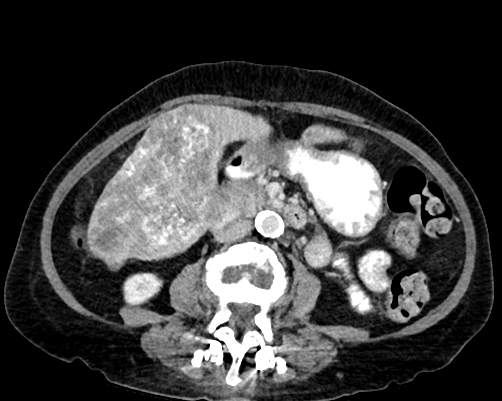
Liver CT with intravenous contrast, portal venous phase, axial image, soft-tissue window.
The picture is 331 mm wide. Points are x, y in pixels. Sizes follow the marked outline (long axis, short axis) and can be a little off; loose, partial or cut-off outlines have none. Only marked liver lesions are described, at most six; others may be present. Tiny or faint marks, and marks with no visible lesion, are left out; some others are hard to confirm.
On this image: There is a mass with heterogeneous enhancement mostly in the right hepatic lobe, subcapsular, measuring about 115 by 71 mm. It ranges from about 75 to 185 HU.
IMPRESSION: Mass with heterogeneous enhancement mostly in the right hepatic lobe, up to 11.5 cm here.